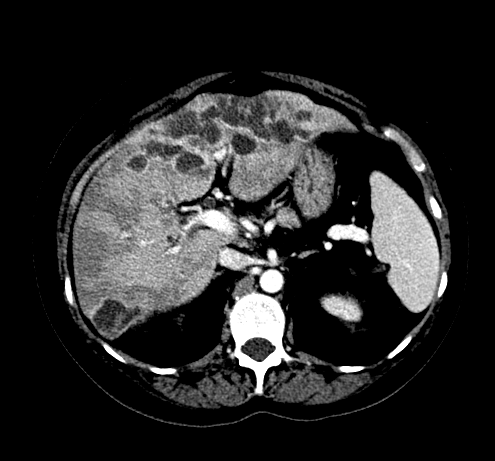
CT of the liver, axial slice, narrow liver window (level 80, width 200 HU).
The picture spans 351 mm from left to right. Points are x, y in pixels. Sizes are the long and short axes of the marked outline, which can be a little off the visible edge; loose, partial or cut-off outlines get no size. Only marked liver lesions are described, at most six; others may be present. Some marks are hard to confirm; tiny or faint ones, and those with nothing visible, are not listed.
{"findings": "At least three marked liver lesions are seen on this slice. (1) Large hypoattenuating lesion, mainly in the left lobe, subcapsular, at (187, 139). (2) Large hypoattenuating lesion in the right liver lobe, abutting the liver capsule, at (114, 316). (3) Rounded hypoattenuating focal lesion, 19 x 16 mm, in the left liver lobe, at (243, 144).", "appearance": "Lesion 1 measures about 50 HU against about 95 HU in the liver around it. It is heterogeneous, ranging from about 20 to 115 HU. It could be a cluster of lesions or two adjacent lesions that have merged.", "impression": "Multiple liver lesions in both lobes. All are hypoattenuating to the liver."}